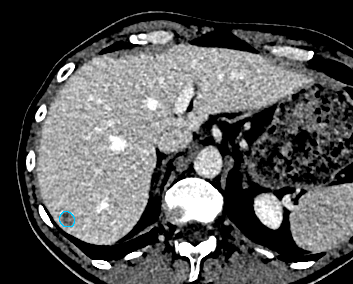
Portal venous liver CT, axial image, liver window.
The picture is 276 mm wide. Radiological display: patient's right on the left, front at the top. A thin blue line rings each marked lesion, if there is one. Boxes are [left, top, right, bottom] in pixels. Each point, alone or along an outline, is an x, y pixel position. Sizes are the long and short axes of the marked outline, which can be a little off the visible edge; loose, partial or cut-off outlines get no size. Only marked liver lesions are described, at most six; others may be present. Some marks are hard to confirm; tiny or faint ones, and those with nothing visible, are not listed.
This slice shows a round hypoattenuating focal lesion in the right liver lobe, toward the back, about 1.2 x 1.0 cm. Its attenuation is about 70 HU; the adjacent liver is about 115 HU.